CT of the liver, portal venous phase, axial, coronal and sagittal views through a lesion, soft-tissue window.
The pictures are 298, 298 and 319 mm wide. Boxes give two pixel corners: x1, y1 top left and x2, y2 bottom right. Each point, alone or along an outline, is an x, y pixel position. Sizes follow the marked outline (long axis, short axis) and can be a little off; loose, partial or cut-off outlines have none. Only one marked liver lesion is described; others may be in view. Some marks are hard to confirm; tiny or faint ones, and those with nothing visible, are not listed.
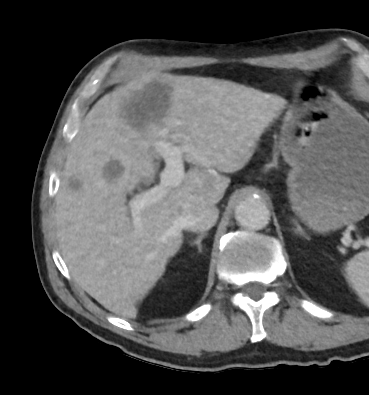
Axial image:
A rounded hypoattenuating lesion is seen in the right lobe; it measures about 18 by 16 mm on this slice. It is hypoattenuating to the liver parenchyma by about 65 HU (25 versus 90 HU). It is well defined. Its outline runs through 111,160 117,160 123,167 123,171 119,177 112,180 107,180 102,174 102,169 104,165.
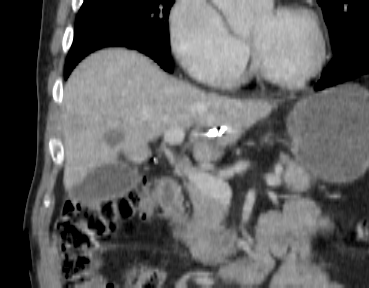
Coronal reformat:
18 by 16 mm. Its edge follows 111,127 116,127 117,130 122,130 123,133 123,141 121,141 120,144 115,144 114,147 109,147 108,144 105,144 102,138 105,130 110,130.
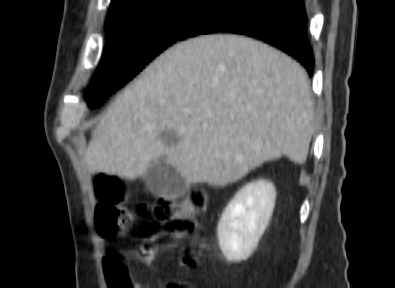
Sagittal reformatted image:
18 by 15 mm. Its outline runs through 166,127 172,127 172,129 176,130 176,132 180,136 180,141 178,142 178,144 173,144 172,147 167,147 166,144 163,144 160,138 161,130 165,130.
IMPRESSION: The lesion is 1.8 x 1.7 x 1.8 cm in extent (transverse x anteroposterior x craniocaudal), about 2.5 mL.